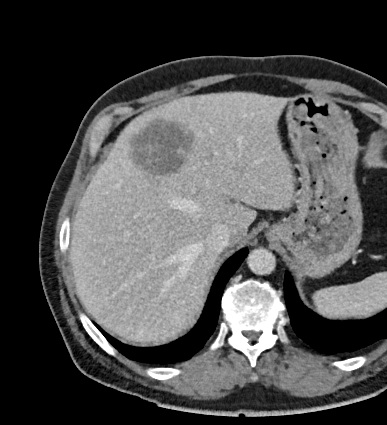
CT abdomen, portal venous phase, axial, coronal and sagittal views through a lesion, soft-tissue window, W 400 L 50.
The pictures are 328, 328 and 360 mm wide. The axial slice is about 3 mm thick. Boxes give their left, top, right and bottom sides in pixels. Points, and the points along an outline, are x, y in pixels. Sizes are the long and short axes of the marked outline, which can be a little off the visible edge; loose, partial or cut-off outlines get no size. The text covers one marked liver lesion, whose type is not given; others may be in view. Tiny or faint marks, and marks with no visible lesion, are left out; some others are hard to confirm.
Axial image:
Round poorly enhancing, hypoattenuating lesion in the liver, about 57 x 49 mm. Its attenuation is about 45 HU; the adjacent liver is about 110 HU. Its bounding box is left=130, top=119, right=194, bottom=175.
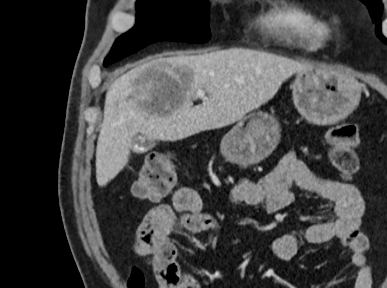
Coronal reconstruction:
58 x 46 mm. It lies within left=130, top=60, right=193, bottom=116.
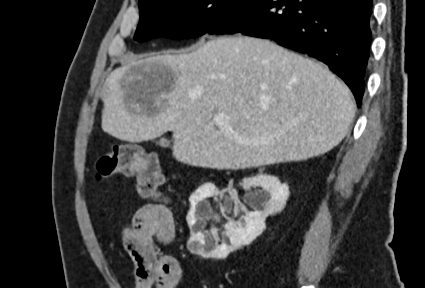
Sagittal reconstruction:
53 x 47 mm. Location on the image: left=119, top=60, right=176, bottom=117.
Summary: The lesion is 5.7 x 5.0 x 4.9 cm in extent (transverse x anteroposterior x craniocaudal), about 66 mL.